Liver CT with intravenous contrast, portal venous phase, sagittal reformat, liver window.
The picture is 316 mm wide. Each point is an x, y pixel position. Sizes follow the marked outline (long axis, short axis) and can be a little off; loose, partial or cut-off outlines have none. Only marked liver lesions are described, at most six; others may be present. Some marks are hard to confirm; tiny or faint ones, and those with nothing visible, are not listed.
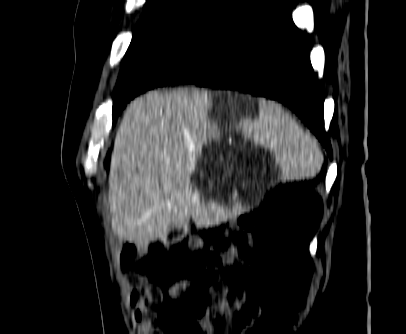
- Findings: A lobulated hypoattenuating mass is seen in the right liver lobe, subcapsular; it measures about 96 by 68 mm overall on this plane.
- Appearance: It measures about 30 HU against about 90 HU in the liver around it. It may consist of adjoining lesions.
- Impression: Lobulated hypoattenuating mass in the right liver lobe, 9.6 cm on this plane.